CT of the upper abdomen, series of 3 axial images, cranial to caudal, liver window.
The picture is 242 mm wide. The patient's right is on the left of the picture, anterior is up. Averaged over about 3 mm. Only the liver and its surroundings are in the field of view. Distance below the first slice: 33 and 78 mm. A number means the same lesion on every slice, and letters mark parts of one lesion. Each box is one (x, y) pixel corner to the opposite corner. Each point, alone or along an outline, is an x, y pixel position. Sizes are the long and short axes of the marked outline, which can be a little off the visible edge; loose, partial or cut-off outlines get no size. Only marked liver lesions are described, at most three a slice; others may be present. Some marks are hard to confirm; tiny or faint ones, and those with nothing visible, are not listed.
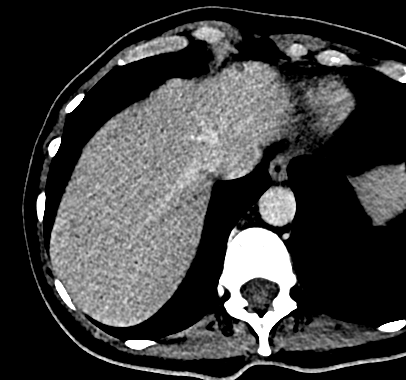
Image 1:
(1) A hypoattenuating focal lesion is seen in the left liver lobe, subcapsular; it measures about 7 mm on this slice. At this size it is too small to characterize. Location on the image: (235, 63) to (245, 72).
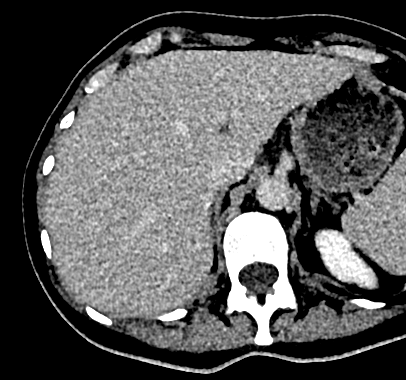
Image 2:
No marked lesion here. The liver measures about 90 HU.
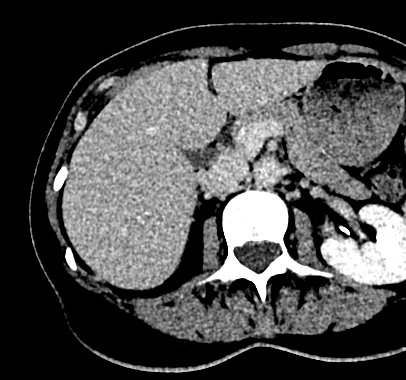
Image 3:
No focal liver lesion is marked on this slice. The liver measures about 90 HU.
Summary: These slices show one marked liver lesion in the left lobe.